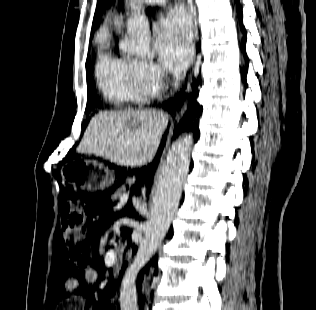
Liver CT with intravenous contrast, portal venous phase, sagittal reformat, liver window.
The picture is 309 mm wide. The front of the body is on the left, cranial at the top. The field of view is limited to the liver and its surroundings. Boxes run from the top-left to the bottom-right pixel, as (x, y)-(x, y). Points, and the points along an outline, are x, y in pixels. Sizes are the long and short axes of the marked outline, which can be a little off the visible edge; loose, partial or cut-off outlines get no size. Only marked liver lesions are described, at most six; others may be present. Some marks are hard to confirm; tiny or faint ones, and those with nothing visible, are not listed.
Description: A round hypoattenuating focal lesion is seen in the left liver lobe; it measures about 16 by 16 mm on this plane. It is hypoattenuating to the liver parenchyma by about 25 HU (70 versus 95 HU). Its bounding box is (126, 117)-(141, 131).
IMPRESSION: Round hypoattenuating focal lesion in the left liver lobe, up to 1.6 cm here.